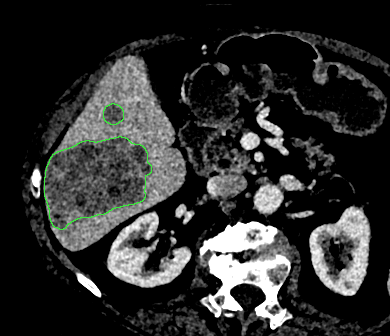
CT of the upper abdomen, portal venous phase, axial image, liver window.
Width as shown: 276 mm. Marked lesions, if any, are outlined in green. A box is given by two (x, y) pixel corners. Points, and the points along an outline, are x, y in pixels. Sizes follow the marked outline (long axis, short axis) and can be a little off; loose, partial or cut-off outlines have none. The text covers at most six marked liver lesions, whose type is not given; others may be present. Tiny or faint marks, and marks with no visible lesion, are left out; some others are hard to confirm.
On this image: One marked liver lesion appears as two separate parts on this slice. (1a) 84 x 57 mm hypoattenuating part in the right lobe, at (91, 178). (1b) 14 x 14 mm rounded hypoattenuating part in the right hepatic lobe, anteriorly, at (113, 114). Part 1a's attenuation is about 65 HU; the adjacent liver is about 110 HU.